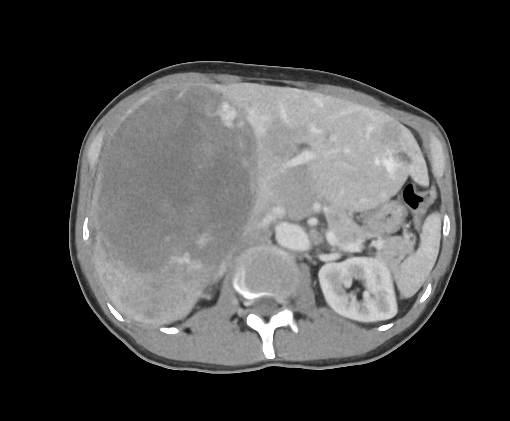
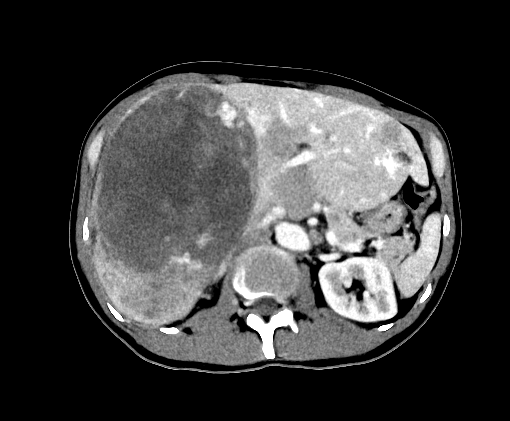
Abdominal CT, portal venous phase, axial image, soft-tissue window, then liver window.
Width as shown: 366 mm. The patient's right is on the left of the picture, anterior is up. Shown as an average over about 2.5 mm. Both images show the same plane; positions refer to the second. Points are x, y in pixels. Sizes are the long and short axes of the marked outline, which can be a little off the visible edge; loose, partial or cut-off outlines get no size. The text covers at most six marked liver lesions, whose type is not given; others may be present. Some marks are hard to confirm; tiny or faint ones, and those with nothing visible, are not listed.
On this image: There are six marked areas on this slice; they are parts of five liver lesions. (1a) 140 by 114 mm hypoattenuating, poorly enhancing part in the liver, at (178, 180). (2) Hypoattenuating lesion, in the left hepatic lobe, at (280, 141). (3) 31 by 30 mm rounded hypoattenuating mass mainly in the left lobe, at (294, 189). (1b) Slightly hypoattenuating part in the right liver lobe, at (150, 302). (4) Hypoattenuating focal lesion in the left hepatic lobe, at (390, 134). It is larger on the slices above. (5) Ovoid hypoattenuating, poorly enhancing focal lesion, 10 by 7 mm, in the left liver lobe, at (402, 156). Part 1a is hypoattenuating to the liver parenchyma by about 40 HU (45 versus 85 HU).
IMPRESSION: Multiple liver lesions in both lobes, up to 14.0 cm here. All are hypoattenuating to the liver.